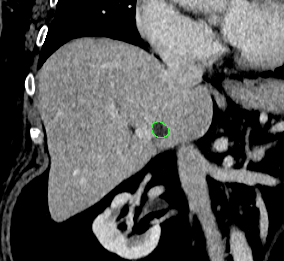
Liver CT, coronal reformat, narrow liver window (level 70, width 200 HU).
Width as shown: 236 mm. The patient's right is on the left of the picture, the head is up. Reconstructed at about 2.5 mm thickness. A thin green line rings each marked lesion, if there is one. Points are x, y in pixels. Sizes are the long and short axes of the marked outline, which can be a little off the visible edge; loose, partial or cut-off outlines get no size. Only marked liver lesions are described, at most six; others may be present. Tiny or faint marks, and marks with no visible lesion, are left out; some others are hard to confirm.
Hypoattenuating lesion in the liver, about 14 x 11 mm. Its attenuation is about 10 HU; the adjacent liver is about 85 HU. It is well circumscribed.